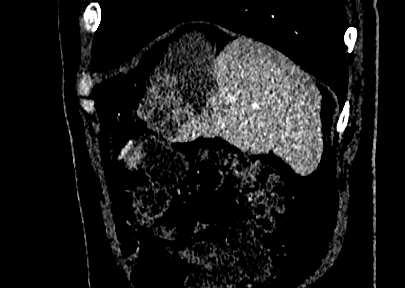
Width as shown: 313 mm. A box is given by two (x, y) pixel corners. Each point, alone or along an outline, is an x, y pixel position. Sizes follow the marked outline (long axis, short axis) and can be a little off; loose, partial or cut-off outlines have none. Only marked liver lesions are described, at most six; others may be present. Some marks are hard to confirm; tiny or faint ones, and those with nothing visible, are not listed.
Liver CT with intravenous contrast, portal venous phase, sagittal reconstruction, liver window.
FINDINGS: A large hypoattenuating mass lesion is seen in the right liver lobe, subcapsular. Its attenuation is about 45 HU; the adjacent liver is about 95 HU. It enhances only in part, measuring from about 20 to 85 HU. It lies at (171, 107).
Summary: Large hypoattenuating mass lesion in the right liver lobe.